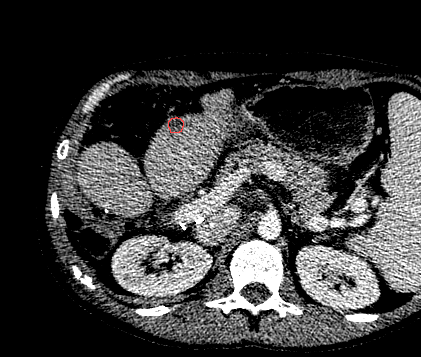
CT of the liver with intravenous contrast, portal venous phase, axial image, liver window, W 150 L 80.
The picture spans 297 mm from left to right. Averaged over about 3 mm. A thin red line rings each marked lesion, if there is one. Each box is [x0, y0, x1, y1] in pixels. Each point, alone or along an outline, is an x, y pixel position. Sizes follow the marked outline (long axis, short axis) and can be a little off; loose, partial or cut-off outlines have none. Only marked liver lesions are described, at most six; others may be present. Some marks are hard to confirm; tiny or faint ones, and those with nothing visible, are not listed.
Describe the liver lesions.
There is a hypoattenuating, poorly enhancing lesion in the liver, measuring about 1.0 x 1.0 cm.
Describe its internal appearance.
Its attenuation is about 45 HU; the adjacent liver is about 85 HU.